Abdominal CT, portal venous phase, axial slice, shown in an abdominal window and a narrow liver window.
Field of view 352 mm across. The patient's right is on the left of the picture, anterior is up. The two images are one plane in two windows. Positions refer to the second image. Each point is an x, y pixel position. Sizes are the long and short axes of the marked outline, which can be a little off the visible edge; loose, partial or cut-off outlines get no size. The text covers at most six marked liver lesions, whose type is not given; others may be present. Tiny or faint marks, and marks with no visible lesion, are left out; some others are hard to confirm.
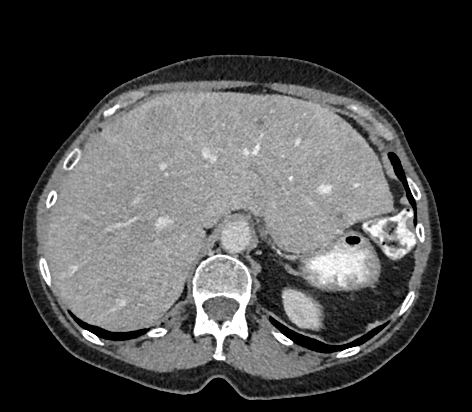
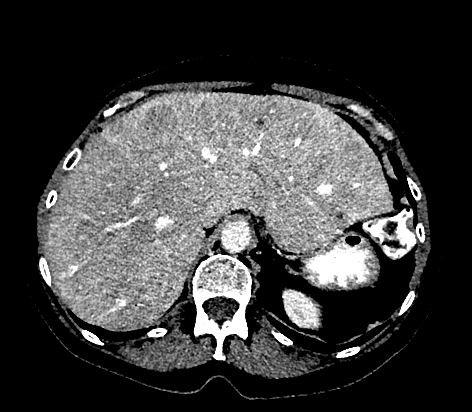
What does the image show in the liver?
This slice shows four marked liver lesions. (1) 27 by 23 mm rounded faintly hypoattenuating lesion in the liver, at (158, 120). (2) Slightly hypoattenuating lesion, in the right liver lobe, at (141, 231). (3) 6 mm hypoattenuating lesion in the left liver lobe, at (260, 121). (4) Hypoattenuating focal lesion, 6 mm, in the left liver lobe, at (340, 215). Lesions 3 and 4 are too small to characterize.
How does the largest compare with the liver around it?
Lesion 1's attenuation is about 85 HU; the adjacent liver is about 100 HU.